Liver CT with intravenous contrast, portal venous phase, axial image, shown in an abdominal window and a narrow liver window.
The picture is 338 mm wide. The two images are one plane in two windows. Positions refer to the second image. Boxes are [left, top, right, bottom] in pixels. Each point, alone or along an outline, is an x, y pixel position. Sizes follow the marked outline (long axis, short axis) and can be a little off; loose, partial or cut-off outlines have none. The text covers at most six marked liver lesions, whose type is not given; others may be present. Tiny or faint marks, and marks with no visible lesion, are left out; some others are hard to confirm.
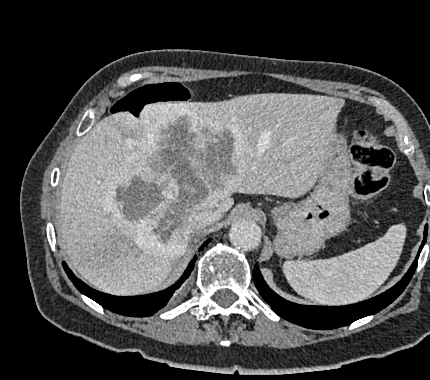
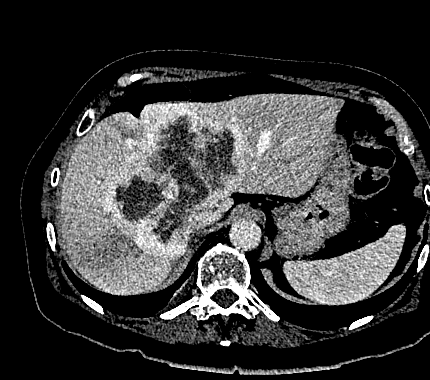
A large mass lesion with heterogeneous contrast enhancement is seen in the liver. It is partially enhancing, ranging from about 20 to 150 HU. It may consist of adjoining lesions. It lies at (188, 166).